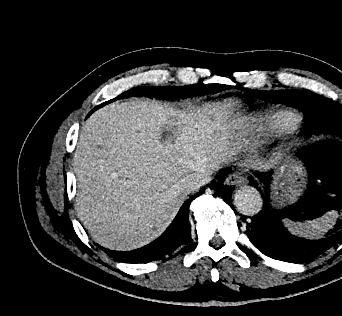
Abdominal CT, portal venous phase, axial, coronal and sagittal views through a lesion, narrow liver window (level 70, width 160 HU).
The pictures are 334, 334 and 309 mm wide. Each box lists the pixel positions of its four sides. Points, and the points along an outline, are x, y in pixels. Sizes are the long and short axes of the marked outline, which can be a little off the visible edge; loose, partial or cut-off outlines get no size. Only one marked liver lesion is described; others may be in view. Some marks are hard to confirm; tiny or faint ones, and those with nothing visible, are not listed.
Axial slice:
This slice shows a hypoattenuating focal lesion in the liver. Its attenuation is about 70 HU; the adjacent liver is about 95 HU. It lies at (169, 133).
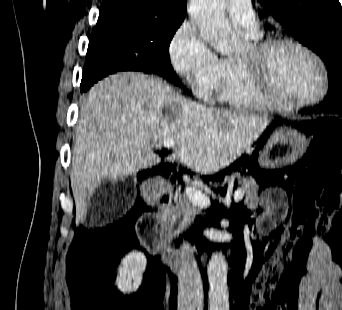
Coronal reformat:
26 x 21 mm. Position: left=159, top=101, right=181, bottom=122.
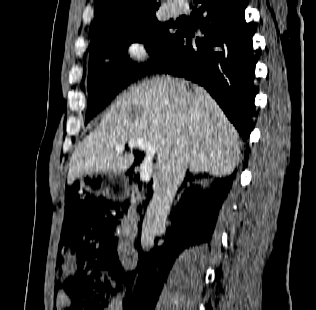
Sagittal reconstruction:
It lies at (132, 111).
IMPRESSION: Hypoattenuating focal lesion in the liver.